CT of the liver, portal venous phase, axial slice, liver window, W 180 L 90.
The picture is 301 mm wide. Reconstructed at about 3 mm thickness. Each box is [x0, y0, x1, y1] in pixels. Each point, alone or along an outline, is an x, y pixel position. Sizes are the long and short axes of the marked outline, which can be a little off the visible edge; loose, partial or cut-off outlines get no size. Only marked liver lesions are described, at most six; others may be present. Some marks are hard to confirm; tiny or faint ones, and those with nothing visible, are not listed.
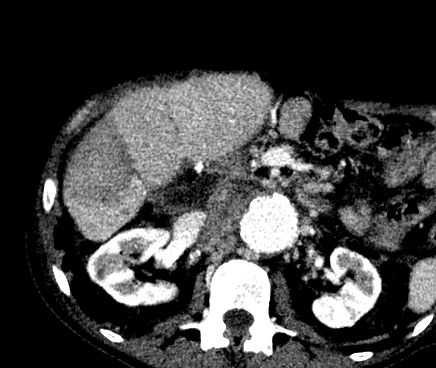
{"findings": "There is a hypoattenuating lesion in the right lobe, measuring about 57 by 45 mm.", "appearance": "It measures about 90 HU against about 110 HU in the liver around it.", "position": "Its outline runs through 104,125 112,125 125,142 128,153 132,160 133,175 128,188 117,203 105,204 98,201 85,203 77,198 73,193 67,177 68,166 70,158 79,144 92,132.", "impression": "Hypoattenuating lesion in the right lobe, 5.7 cm on this slice."}